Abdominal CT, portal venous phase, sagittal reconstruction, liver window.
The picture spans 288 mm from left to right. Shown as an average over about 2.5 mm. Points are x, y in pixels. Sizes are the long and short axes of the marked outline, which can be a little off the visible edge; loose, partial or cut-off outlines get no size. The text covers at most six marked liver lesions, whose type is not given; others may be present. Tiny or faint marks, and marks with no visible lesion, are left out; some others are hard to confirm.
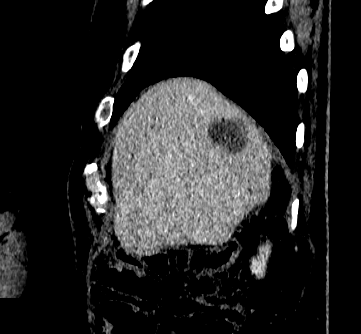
Round hypoattenuating lesion in the right hepatic lobe, toward the back, about 34 x 28 mm. Its attenuation is about 30 HU; the adjacent liver is about 80 HU.